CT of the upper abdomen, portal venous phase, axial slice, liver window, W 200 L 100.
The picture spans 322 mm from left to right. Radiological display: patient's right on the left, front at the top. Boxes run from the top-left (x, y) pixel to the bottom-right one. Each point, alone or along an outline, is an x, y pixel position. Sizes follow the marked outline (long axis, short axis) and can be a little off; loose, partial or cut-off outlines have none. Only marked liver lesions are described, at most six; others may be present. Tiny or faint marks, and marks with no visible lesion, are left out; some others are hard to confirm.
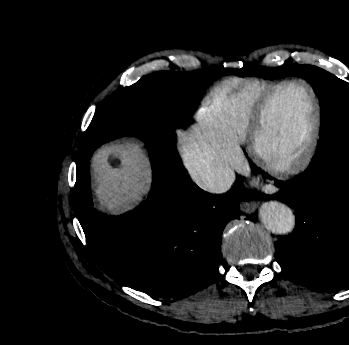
This slice shows a hypoattenuating lesion in the right hepatic lobe, about 14 by 11 mm. It measures about 25 HU against about 100 HU in the liver around it. It is well defined. Its outline runs through 110,155 115,156 120,160 119,166 113,167 109,164 108,157.